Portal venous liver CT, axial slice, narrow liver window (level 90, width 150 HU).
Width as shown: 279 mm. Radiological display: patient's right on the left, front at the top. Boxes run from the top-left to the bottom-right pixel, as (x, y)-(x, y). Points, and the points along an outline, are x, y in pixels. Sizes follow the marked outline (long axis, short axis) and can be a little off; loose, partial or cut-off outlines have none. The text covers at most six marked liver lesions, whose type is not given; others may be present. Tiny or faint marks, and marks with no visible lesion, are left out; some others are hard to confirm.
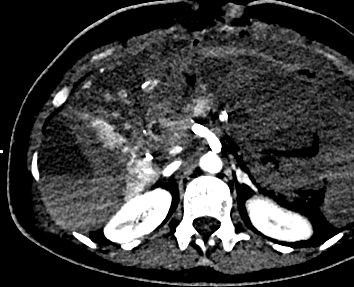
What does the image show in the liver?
One marked liver lesion appears as two separate parts on this slice. (1a) Large part, in the right liver lobe, at (83, 178). (1b) Part mostly in the right hepatic lobe, at (118, 96).
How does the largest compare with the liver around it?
Part 1a enhances only in part, measuring from about 20 to 85 HU.